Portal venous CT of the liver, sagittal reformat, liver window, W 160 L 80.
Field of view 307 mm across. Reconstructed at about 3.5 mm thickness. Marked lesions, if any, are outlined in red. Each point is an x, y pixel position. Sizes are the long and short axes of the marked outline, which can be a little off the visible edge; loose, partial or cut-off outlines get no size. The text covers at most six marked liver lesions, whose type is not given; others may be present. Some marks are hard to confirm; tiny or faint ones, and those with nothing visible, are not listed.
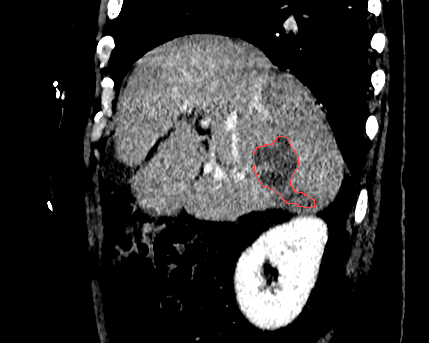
On this image: This plane shows a hypoattenuating, poorly enhancing lesion in the right liver lobe, posteriorly, about 57 by 32 mm overall. It measures about 50 HU against about 85 HU in the liver around it. It could be a cluster of lesions or two adjacent lesions that have merged.
Summary: Hypoattenuating, poorly enhancing lesion in the right liver lobe, up to 5.7 cm here.